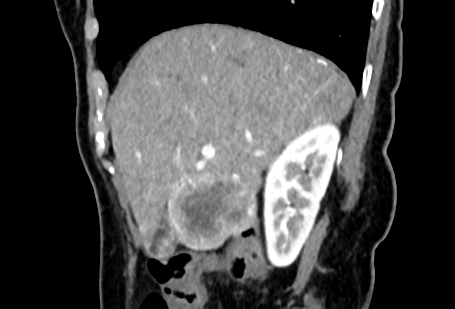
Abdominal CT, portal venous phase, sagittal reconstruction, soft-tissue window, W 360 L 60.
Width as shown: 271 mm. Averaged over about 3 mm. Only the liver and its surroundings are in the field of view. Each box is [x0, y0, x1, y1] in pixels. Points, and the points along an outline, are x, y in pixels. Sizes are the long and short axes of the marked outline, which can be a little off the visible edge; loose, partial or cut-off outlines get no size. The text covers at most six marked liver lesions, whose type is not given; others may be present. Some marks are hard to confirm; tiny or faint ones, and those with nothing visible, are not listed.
- Findings: This plane shows a lesion with heterogeneous enhancement in the right hepatic lobe, subcapsular, about 55 by 43 mm.
- Appearance: It enhances only in part, measuring from about 30 to 135 HU.
- Position: Its edge follows 180,178 233,178 237,190 257,190 253,209 242,231 230,231 228,236 218,236 213,246 187,246 185,241 180,241 180,227 171,209 173,190 177,189.
- Impression: Lesion with heterogeneous enhancement in the right hepatic lobe, up to 5.5 cm here.